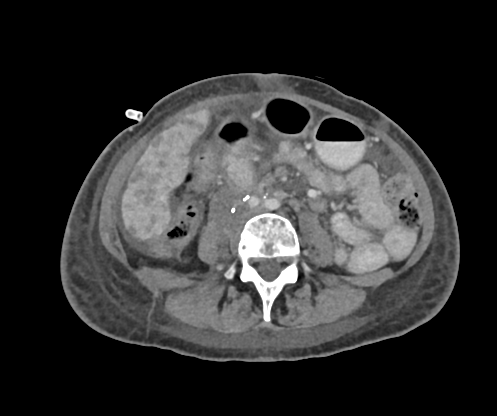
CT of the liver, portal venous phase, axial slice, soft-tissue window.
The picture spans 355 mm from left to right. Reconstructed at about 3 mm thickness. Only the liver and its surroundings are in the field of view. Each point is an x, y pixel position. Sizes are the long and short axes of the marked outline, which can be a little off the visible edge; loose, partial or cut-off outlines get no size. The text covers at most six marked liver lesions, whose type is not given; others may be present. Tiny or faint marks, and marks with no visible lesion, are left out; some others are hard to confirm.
On this image: There is a lesion in the right liver lobe. This slice passes near its lower end. Position: (169, 157).
Conclusion: Lesion in the right liver lobe.